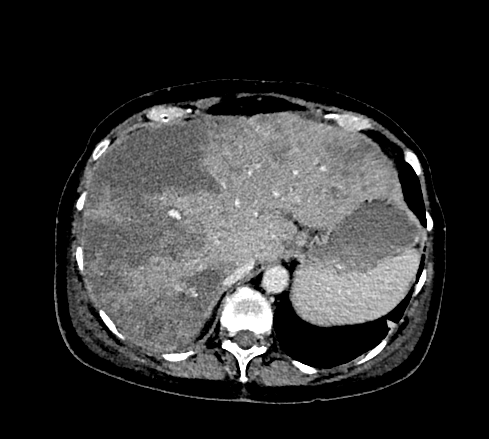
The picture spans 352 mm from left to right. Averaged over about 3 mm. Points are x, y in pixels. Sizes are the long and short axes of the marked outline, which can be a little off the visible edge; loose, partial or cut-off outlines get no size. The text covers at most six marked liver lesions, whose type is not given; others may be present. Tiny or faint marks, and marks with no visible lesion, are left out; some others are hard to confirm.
Liver CT, axial slice, narrow liver window (level 50, width 200 HU).
FINDINGS: There are four marked areas on this slice; they are parts of three liver lesions. (1a) Hypoattenuating part in the liver, 140 x 98 mm overall, at (148, 162). (2) Lobulated mildly hypoattenuating mass in the left liver lobe, at (350, 162). (1b) Large hypoattenuating part in the liver, at (197, 293). (3) Slightly hypoattenuating lesion, in the left hepatic lobe, at (279, 145). Part 1a's attenuation is about 35 HU; the adjacent liver is about 60 HU. It could be a cluster of lesions or two adjacent lesions that have merged.
Summary: Multiple liver lesions in both lobes, up to 14.0 cm here. All are hypoattenuating to the liver.